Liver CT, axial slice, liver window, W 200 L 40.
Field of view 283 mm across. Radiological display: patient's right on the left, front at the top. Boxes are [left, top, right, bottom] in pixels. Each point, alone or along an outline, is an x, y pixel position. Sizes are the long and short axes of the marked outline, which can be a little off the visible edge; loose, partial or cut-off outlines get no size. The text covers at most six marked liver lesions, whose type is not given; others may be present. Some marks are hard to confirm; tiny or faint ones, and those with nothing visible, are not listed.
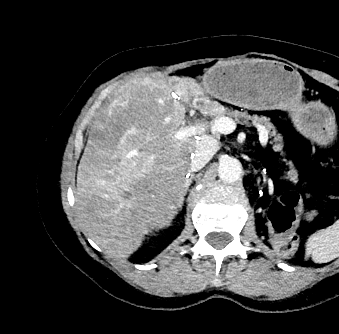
Description: At least two marked liver lesions are seen on this slice. (1) Lesion in the right lobe, at (107, 129). (2) Hypoattenuating lesion, 7 mm, in the right liver lobe, within [123, 192, 130, 198]. Lesion 2 is too small to characterize.
Impression: Multiple liver lesions in the right lobe.